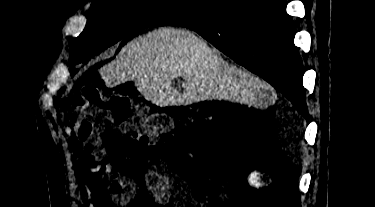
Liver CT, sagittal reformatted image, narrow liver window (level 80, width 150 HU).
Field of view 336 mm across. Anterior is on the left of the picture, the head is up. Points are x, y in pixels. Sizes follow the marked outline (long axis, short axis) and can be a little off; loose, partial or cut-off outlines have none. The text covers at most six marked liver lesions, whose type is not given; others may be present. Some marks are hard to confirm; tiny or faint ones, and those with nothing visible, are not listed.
An ovoid hypoattenuating lesion is seen in the right liver lobe; it measures about 1.6 x 1.2 cm on this plane. It measures about 45 HU against about 85 HU in the liver around it.